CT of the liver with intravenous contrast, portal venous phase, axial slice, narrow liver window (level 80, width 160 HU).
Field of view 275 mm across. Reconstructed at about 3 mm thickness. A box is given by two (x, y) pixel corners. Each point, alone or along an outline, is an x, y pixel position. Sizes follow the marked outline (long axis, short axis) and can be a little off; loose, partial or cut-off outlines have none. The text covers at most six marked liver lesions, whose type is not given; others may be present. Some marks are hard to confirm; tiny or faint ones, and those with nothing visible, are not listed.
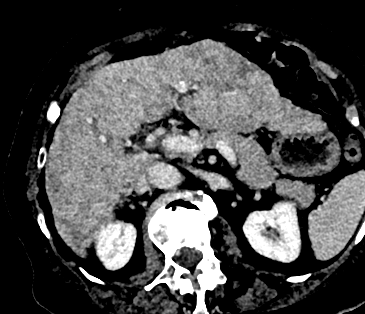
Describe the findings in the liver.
This slice shows at least two marked liver lesions. (1) Mildly hypoattenuating lesion, in the right hepatic lobe, toward the back, at (76, 238). (2) Faintly hypoattenuating lesion, in the right lobe, at (53, 179).
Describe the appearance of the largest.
Lesion 1 measures about 70 HU against about 85 HU in the liver around it.